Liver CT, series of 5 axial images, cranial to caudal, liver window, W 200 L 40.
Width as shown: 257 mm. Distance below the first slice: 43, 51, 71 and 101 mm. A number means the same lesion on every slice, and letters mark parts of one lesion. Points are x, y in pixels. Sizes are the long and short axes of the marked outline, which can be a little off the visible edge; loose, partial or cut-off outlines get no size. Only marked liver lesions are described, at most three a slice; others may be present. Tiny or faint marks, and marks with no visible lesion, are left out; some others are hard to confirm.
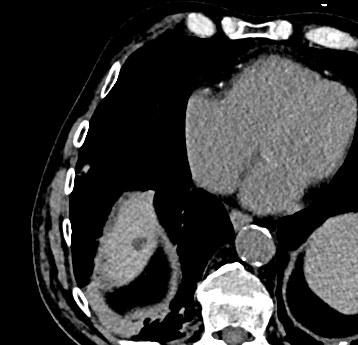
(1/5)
(1) A hypoattenuating lesion is seen in the right liver lobe, posteriorly; it measures about 11 by 9 mm on this slice. Its attenuation is about 15 HU; the adjacent liver is about 60 HU. Location on the image: (138, 244).
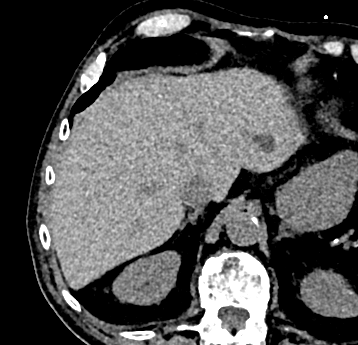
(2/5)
(2) A hypoattenuating focal lesion is seen in the left hepatic lobe; it measures about 18 by 13 mm on this slice. It measures about 15 HU against about 60 HU in the liver around it.
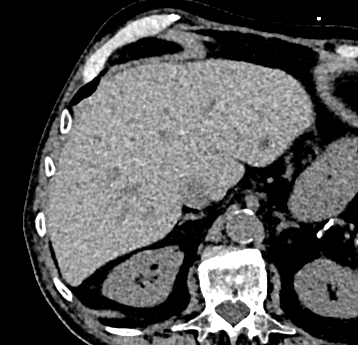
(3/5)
(2) This slice shows a hypoattenuating lesion in the left liver lobe. It is larger on the slices above. It lies at (265, 142).
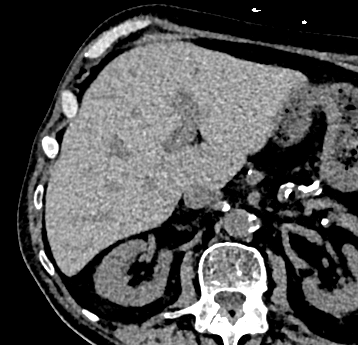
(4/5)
No marked lesion here. Liver attenuation is about 65 HU.
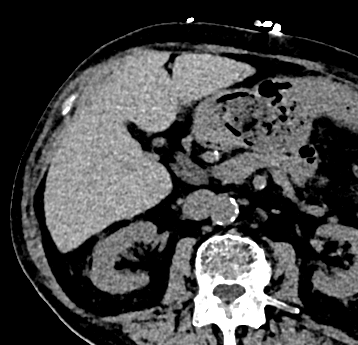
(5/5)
No marked lesion here. Liver attenuation is about 65 HU.
IMPRESSION: The scan holds two marked liver lesions in both lobes. The largest spans 17 mm transverse, 13 mm anteroposterior and 16 mm craniocaudal, volume about 1.7 mL. Together the marked lesions hold about 2.2 mL.